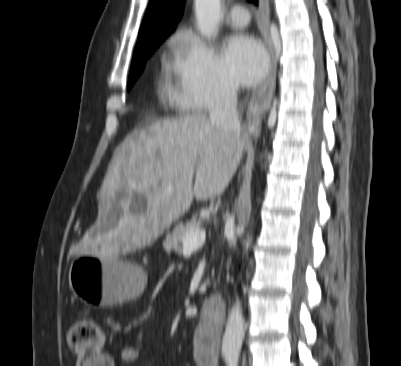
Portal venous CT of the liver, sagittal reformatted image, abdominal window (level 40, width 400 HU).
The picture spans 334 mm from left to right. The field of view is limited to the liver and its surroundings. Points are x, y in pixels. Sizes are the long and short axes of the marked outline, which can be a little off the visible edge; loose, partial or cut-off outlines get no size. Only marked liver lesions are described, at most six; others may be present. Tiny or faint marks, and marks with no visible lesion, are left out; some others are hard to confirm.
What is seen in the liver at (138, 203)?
Hypoattenuating lesion in the left lobe, about 2.2 x 1.8 cm. Its attenuation is about 15 HU; the adjacent liver is about 80 HU. It is well circumscribed.
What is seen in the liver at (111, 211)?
Lobulated hypoattenuating lesion in the left lobe, subcapsular. Its attenuation is about 35 HU; the adjacent liver is about 75 HU. It is partially enhancing, ranging from about 15 to 80 HU. It could be a cluster of lesions or two adjacent lesions that have merged.